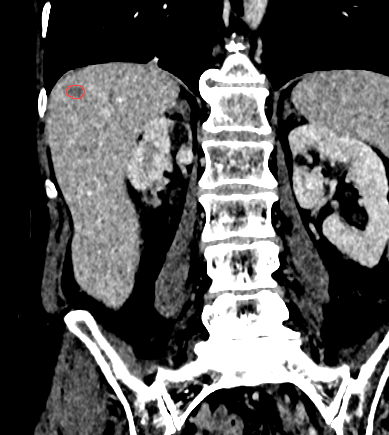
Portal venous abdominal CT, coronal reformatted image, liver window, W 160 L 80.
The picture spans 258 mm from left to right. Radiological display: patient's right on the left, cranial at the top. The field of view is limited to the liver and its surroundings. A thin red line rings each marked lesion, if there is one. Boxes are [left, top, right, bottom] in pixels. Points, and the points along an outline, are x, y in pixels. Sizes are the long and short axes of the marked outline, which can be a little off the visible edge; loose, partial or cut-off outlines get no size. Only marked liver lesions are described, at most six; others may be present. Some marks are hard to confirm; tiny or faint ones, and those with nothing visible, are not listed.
There is an ovoid hypoattenuating lesion in the right lobe, measuring about 11 x 8 mm. Its attenuation is about 65 HU; the adjacent liver is about 95 HU.